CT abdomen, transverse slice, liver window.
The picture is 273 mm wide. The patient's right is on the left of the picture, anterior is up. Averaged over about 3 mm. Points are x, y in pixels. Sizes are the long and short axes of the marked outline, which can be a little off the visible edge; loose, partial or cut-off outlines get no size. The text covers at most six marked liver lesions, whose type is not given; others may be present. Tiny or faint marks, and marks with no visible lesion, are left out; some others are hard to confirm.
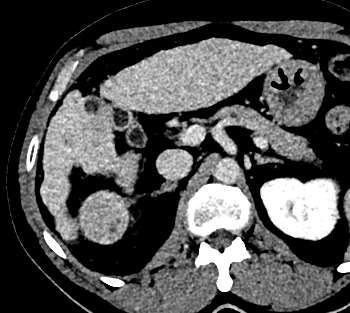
On this image: This slice shows two marked liver lesions. (1) Faintly hypoattenuating mass lesion, in the right liver lobe, toward the back, at (101, 220). (2) 13 by 12 mm hypoattenuating lesion in the right liver lobe, anteriorly, at (92, 105). Lesion 1 measures about 95 HU against about 110 HU in the liver around it.
Conclusion: Multiple liver lesions in the right lobe.